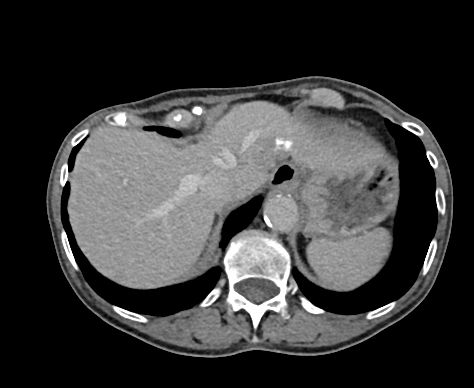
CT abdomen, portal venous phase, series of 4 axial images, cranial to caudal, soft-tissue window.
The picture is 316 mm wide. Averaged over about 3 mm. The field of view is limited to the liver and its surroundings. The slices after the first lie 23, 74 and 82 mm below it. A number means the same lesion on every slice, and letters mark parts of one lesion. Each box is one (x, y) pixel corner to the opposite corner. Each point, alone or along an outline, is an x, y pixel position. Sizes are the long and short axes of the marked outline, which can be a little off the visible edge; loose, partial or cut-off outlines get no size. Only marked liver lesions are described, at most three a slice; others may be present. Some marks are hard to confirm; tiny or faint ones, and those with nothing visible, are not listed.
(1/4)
(1) There is a heterogeneous focal lesion in the liver, measuring about 25 by 18 mm. Its attenuation is heterogeneous, from about 70 to 190 HU. Its bounding box is (254, 139) to (289, 166).
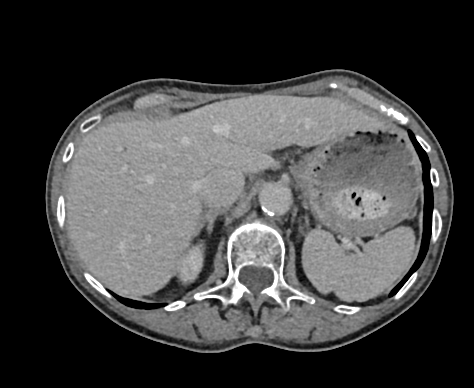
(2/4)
No marked lesion here.
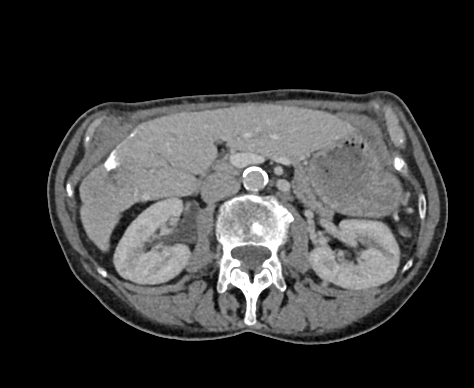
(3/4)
(2) This slice shows a heterogeneous mass lesion in the right liver lobe. It is heterogeneous, ranging from about 45 to 145 HU. It contains markedly hyperattenuating material (over 300 HU) at (110, 164). It lies at (118, 176).
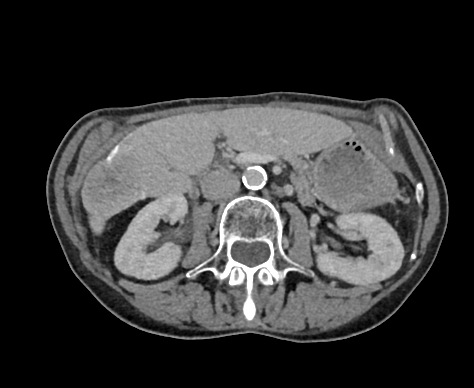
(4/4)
(2) This slice shows a hypoattenuating mass in the right hepatic lobe, about 42 by 30 mm. It is hypoattenuating to the liver parenchyma by about 20 HU (70 versus 90 HU). Location on the image: (85, 154) to (139, 206).
Impression: The scan holds two marked liver lesions.